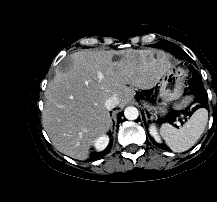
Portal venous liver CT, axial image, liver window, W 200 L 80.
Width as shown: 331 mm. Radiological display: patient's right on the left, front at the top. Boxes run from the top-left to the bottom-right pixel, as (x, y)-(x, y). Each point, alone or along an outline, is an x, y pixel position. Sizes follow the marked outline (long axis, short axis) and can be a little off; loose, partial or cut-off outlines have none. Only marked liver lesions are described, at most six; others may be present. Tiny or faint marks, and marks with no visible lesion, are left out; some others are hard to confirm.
On this image: Three focal liver lesions are marked on this slice. (1) Lobulated lesion with heterogeneous contrast enhancement, in the left lobe, at (128, 65). (2) 27 by 18 mm ovoid hypoattenuating focal lesion in the right lobe, anteriorly, within (58, 58)-(72, 72). (3) Slightly hypoattenuating lesion, 21 by 10 mm, in the left lobe, within (145, 53)-(157, 61). Lesion 1's outline is notched, as when neighboring lesions touch.
Conclusion: Three liver lesions in both lobes on this slice.